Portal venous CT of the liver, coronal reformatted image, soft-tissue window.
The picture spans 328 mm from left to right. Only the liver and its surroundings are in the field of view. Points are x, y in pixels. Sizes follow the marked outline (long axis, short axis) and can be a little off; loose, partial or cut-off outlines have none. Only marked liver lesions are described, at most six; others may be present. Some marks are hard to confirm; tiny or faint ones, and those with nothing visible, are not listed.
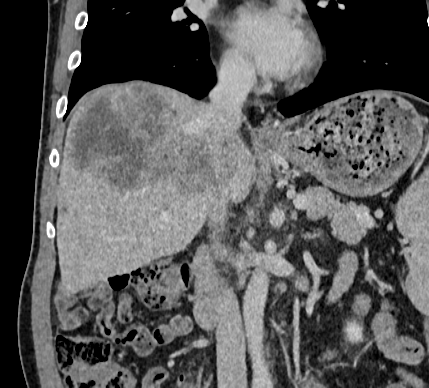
This plane shows two marked liver lesions. (1) Large lobulated hypoattenuating mass, mainly in the right lobe, at (132, 142). (2) Hypoattenuating focal lesion, in the right hepatic lobe, at (64, 209). Only its margin lies in this plane. Lesion 1's attenuation is about 50 HU; the adjacent liver is about 90 HU. It is partially enhancing, ranging from about 10 to 85 HU. It may consist of adjoining lesions.